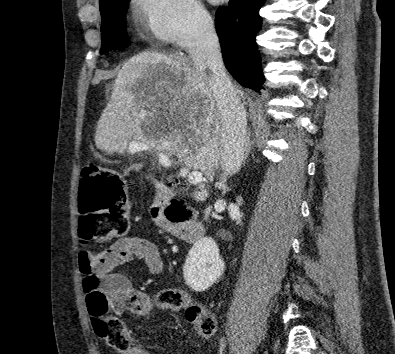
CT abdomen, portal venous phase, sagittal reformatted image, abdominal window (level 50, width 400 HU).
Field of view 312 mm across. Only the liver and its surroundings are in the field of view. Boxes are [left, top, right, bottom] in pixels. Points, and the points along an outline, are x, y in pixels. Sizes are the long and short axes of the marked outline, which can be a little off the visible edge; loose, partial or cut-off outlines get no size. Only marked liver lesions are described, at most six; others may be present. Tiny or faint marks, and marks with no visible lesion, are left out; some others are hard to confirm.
On this image: One marked liver lesion appears as two separate parts on this plane. (1a) Large hypoattenuating part mostly in the left hepatic lobe, at (173, 111). (1b) Hypoattenuating part in the liver, at (207, 72). Part 1a measures about 55 HU against about 100 HU in the liver around it. It enhances only in part, measuring from about 15 to 110 HU.